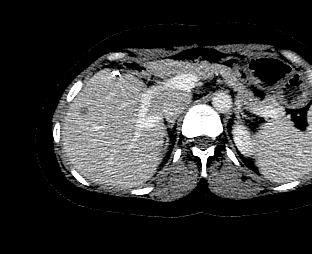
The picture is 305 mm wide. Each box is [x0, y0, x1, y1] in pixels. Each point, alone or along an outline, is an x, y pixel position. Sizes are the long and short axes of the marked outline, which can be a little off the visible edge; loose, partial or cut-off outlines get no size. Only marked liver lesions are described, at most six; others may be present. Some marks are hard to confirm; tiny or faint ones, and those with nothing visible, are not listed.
Abdominal CT with intravenous contrast, portal venous phase, axial image, liver window, W 180 L 80.
Round hypoattenuating focal lesion in the right liver lobe, about 10 by 9 mm. It measures about 70 HU against about 105 HU in the liver around it. Its bounding box is [79, 107, 88, 115].